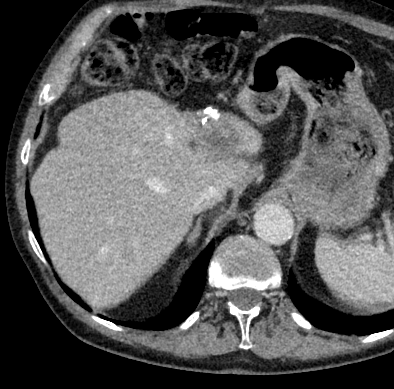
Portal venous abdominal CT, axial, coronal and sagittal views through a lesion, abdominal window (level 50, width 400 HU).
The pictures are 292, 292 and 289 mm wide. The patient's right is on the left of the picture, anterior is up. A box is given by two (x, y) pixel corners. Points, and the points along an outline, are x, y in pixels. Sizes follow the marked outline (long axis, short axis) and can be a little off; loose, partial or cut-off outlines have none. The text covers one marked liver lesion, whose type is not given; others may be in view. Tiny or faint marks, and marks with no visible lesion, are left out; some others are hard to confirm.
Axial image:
There is a hypoattenuating lesion mostly in the left hepatic lobe, measuring about 40 by 31 mm. It measures about 55 HU against about 105 HU in the liver around it. It enhances only in part, measuring from about 20 to 85 HU. Its outline runs through (220, 119) (229, 120) (240, 133) (242, 141) (231, 157) (222, 161) (212, 161) (208, 159) (202, 151) (195, 151) (191, 149) (189, 146) (189, 142) (194, 139) (203, 128).
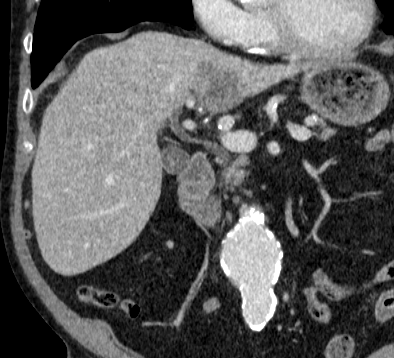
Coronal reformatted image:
41 by 37 mm. Outline: (208, 59) (211, 59) (212, 61) (219, 63) (220, 65) (231, 67) (232, 69) (237, 71) (242, 88) (241, 95) (236, 103) (222, 109) (209, 109) (203, 107) (198, 101) (190, 96) (189, 90) (197, 87) (197, 67) (200, 62) (207, 61).
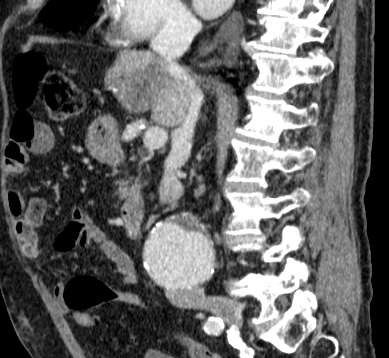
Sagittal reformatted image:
40 by 34 mm. Outline: (150, 62) (158, 63) (164, 71) (164, 81) (161, 91) (155, 103) (152, 104) (150, 107) (144, 109) (128, 108) (121, 99) (118, 77) (120, 74) (124, 73) (127, 70) (133, 69) (134, 67) (141, 65) (142, 63).
IMPRESSION: The lesion is 4.0 x 3.6 x 3.9 cm in extent (transverse x anteroposterior x craniocaudal), about 22 mL.